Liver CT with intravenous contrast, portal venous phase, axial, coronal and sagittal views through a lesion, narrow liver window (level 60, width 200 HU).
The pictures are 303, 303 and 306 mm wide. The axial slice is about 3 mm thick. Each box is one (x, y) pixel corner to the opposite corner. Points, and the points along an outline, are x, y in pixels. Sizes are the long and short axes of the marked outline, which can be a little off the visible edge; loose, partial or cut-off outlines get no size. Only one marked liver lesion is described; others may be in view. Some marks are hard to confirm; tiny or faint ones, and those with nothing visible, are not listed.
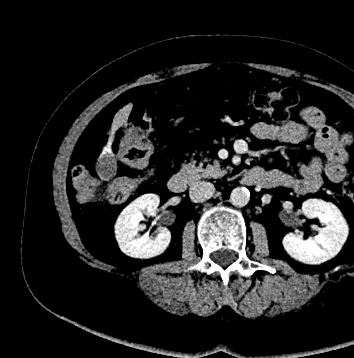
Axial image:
There is an ovoid lesion in the right lobe, measuring about 2.4 x 1.6 cm. It lies within (97, 152) to (114, 178).
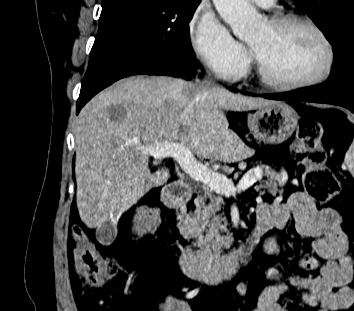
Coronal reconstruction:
2.2 x 1.5 cm. Its bounding box is (96, 220) to (115, 244).
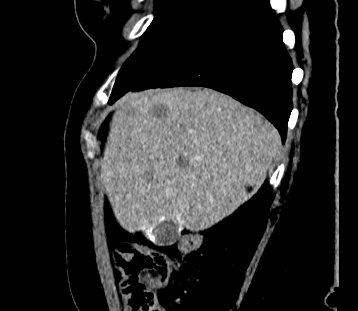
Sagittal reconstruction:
Position: (165, 233).
Conclusion: Ovoid lesion in the right lobe.